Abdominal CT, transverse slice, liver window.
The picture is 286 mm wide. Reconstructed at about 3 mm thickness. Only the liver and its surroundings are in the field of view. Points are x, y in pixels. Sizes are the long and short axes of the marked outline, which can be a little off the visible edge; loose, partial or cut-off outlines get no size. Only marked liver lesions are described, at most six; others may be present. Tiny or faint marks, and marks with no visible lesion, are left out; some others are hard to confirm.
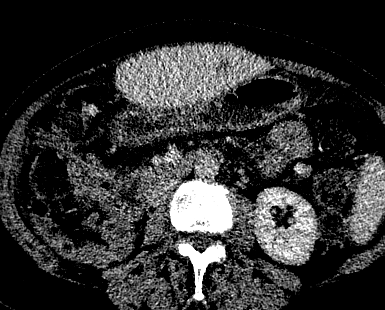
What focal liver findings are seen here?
There is a hypoattenuating lesion in the liver, measuring about 12 x 10 mm.
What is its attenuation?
It is hypoattenuating to the liver parenchyma by about 40 HU (55 versus 95 HU).
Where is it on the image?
Position: (224, 66).